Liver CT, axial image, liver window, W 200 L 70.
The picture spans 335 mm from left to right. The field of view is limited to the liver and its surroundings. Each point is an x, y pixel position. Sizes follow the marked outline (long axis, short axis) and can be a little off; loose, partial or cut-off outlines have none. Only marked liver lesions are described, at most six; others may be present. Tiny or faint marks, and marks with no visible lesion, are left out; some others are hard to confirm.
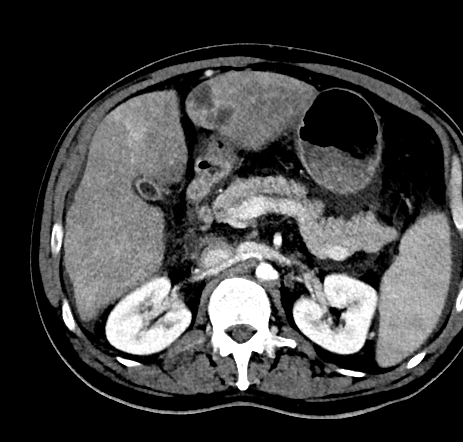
Findings: Two marked liver lesions are seen on this slice. (1) Hypoattenuating lesion, 34 x 18 mm overall, in the left lobe, at (202, 98). (2) Faintly hypoattenuating focal lesion in the liver, at (173, 172). Lesion 1's attenuation is about 35 HU; the adjacent liver is about 70 HU. Its outline is notched, as when neighboring lesions touch.
Summary: Multiple liver lesions.